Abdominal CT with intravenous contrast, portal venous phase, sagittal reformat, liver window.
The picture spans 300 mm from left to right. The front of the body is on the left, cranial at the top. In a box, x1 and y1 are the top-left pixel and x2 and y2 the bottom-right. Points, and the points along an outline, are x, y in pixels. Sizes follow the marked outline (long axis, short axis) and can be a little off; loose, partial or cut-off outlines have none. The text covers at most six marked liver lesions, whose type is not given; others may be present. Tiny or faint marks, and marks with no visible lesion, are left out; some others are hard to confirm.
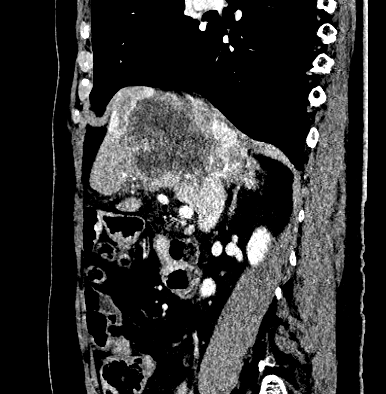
- Findings: There is a large hypoattenuating lesion in the liver.
- Appearance: It is hypoattenuating to the liver parenchyma by about 40 HU (45 versus 85 HU). It enhances only in part, measuring from about 15 to 95 HU.
- Position: It lies at (169, 139).
- Impression: Large hypoattenuating lesion in the liver on this plane.